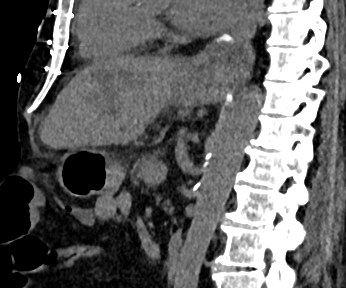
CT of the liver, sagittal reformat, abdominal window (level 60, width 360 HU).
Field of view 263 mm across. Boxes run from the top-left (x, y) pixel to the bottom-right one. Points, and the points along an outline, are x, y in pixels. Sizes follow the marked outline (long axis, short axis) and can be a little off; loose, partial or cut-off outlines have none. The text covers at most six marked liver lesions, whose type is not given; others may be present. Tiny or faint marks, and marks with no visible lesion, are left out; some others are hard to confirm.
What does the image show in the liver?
This plane shows a lesion in the left hepatic lobe.
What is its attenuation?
It may consist of adjoining lesions.
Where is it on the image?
It lies at (109, 83).